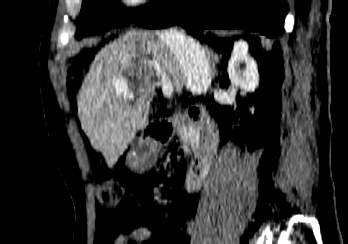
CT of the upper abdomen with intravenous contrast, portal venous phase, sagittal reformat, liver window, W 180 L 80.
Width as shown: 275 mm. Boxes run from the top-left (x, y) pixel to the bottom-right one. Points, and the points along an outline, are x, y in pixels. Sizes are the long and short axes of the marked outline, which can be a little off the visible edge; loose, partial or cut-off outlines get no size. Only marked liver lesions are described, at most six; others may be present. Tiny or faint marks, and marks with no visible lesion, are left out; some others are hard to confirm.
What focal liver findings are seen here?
There is a hypoattenuating lesion in the liver.
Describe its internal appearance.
Its attenuation is about 65 HU; the adjacent liver is about 95 HU.
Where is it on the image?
It lies at (139, 77).